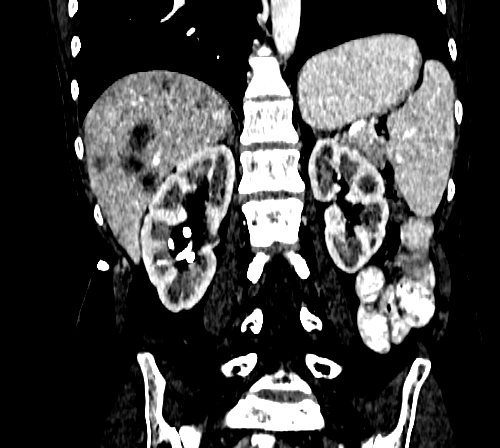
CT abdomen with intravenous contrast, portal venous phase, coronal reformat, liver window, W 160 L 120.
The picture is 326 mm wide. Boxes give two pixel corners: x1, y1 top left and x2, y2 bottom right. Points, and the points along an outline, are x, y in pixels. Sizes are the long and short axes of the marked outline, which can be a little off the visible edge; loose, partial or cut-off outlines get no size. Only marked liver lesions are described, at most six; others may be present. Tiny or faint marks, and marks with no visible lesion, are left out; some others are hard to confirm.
On this image: Four marked liver lesions are seen on this plane. (1) Hypoattenuating lesion, 4.6 x 1.8 cm overall, in the right hepatic lobe, outline 138,122 148,122 153,126 153,137 145,149 144,158 147,165 154,168 159,175 161,185 159,188 150,188 149,192 144,190 139,181 138,174 130,174 129,171 125,171 122,167 122,156 126,151 127,138 133,126. (2) Hypoattenuating focal lesion, 1.0 x 0.9 cm, in the right hepatic lobe, outline 96,156 105,156 106,165 102,169 97,169 94,165. (3) Hypoattenuating lesion in the right liver lobe, at (165, 82). This plane passes near its edge. (4) Hypoattenuating lesion, in the right hepatic lobe, at (201, 103). Only its margin lies in this plane. Lesion 1's attenuation is about 65 HU; the adjacent liver is about 135 HU. It is partially enhancing. Its outline is notched, as when neighboring lesions touch.
Summary: Multiple liver lesions in the right lobe, up to 4.6 cm here. All are hypoattenuating to the liver.